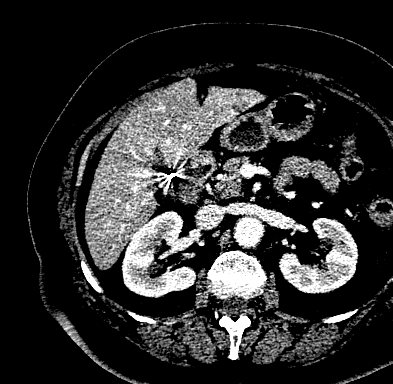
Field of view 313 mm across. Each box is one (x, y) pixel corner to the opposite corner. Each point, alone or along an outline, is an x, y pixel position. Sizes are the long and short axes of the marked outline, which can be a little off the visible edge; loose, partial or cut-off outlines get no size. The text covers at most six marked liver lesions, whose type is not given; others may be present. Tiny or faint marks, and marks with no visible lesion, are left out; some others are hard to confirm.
Liver CT, transverse slice, narrow liver window (level 60, width 160 HU).
On this image: A hypoattenuating lesion is seen in the liver, subcapsular. It is hypoattenuating to the liver parenchyma by about 45 HU (40 versus 85 HU). It lies at (161, 158).
Summary: Hypoattenuating lesion in the liver.